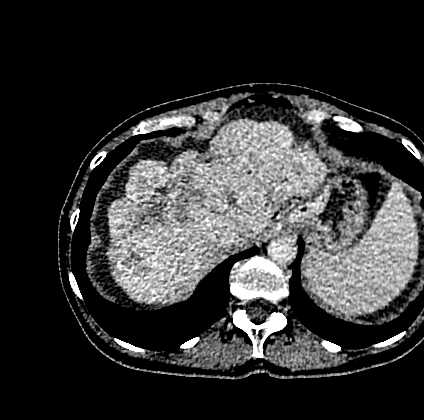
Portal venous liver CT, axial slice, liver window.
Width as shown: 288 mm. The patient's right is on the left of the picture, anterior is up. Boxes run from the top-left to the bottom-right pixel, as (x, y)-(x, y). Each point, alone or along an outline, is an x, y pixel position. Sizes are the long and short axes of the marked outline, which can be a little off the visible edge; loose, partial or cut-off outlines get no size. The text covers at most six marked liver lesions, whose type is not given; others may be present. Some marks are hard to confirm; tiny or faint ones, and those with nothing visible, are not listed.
- Findings: This slice shows two marked areas that join into one lesion outside it. (1a) Large slightly hypoattenuating part, mostly in the right hepatic lobe, at (163, 199). (1b) Hypoattenuating part, in the right liver lobe, at (132, 258).
- Appearance: Part 1a's attenuation is about 80 HU; the adjacent liver is about 95 HU. It enhances unevenly, from about 45 to 115 HU.